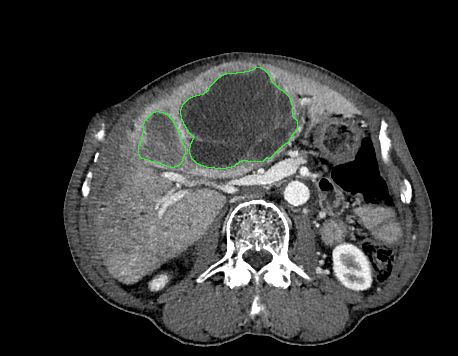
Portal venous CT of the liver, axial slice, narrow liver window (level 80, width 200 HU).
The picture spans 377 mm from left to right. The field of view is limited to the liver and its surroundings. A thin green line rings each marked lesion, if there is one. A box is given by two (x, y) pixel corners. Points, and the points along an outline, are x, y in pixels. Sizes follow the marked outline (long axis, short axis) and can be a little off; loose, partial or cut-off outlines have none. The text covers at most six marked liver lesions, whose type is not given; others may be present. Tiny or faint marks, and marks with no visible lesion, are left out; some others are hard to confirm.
One marked liver lesion appears as two separate parts on this slice. (1a) Hypoattenuating part, 96 x 79 mm, mostly in the left hepatic lobe, at (244, 116). (1b) 47 x 36 mm ovoid hypoattenuating part mostly in the right hepatic lobe, at (161, 142). Part 1a measures about 35 HU against about 90 HU in the liver around it. It is well defined.